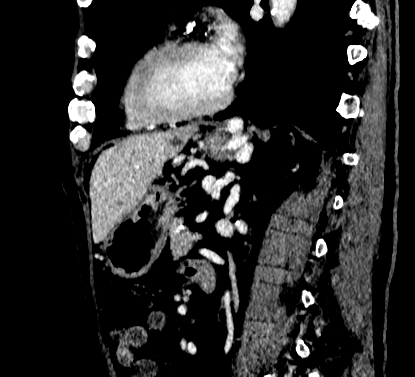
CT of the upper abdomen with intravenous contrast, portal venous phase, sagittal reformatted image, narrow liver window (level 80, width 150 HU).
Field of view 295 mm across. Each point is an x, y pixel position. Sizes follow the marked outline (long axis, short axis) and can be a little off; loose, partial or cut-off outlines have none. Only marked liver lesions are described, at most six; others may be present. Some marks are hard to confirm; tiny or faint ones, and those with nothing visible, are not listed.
FINDINGS: A hypoattenuating lesion is seen in the left liver lobe; it measures about 7 x 5 mm on this plane. It is too small to characterize. It lies at (176, 142).
Summary: Hypoattenuating lesion in the left liver lobe, 7 mm on this plane.